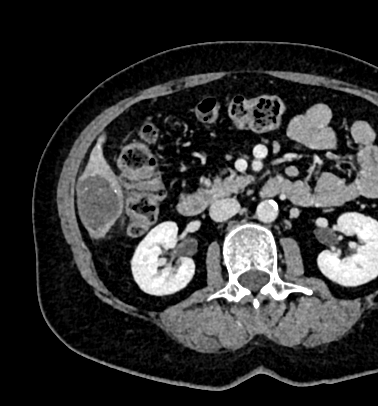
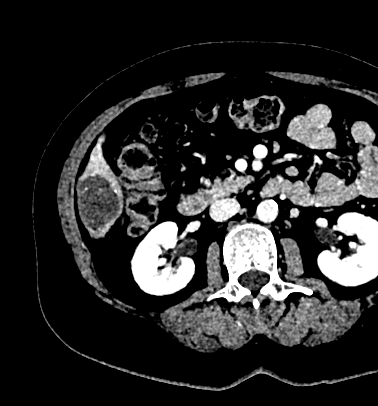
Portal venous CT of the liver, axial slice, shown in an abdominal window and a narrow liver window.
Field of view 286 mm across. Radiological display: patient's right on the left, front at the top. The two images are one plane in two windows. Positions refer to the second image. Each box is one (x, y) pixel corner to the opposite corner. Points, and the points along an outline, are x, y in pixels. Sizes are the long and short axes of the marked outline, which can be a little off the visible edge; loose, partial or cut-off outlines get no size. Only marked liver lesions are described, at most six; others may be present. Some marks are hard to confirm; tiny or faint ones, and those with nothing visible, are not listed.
On this image: Ovoid mass in the right liver lobe, abutting the liver capsule, about 41 x 29 mm. Its bounding box is (80, 176) to (118, 229).
IMPRESSION: Ovoid mass in the right liver lobe, up to 4.1 cm here.